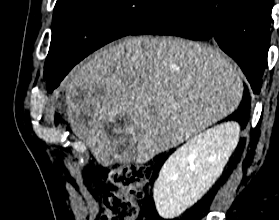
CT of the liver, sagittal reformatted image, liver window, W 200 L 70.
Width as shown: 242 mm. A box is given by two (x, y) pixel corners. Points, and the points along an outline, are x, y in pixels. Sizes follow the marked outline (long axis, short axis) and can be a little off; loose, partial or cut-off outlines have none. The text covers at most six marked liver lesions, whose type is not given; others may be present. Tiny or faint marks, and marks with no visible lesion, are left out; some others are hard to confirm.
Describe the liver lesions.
This plane shows two marked liver lesions. (1) Large hypoattenuating lesion, in the right liver lobe, at (124, 134). (2) Hypoattenuating lesion, in the right liver lobe, at (143, 47). This plane passes near its edge.
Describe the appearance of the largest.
Lesion 1 is hypoattenuating to the liver parenchyma by about 20 HU (60 versus 80 HU). Its outline is notched, as when neighboring lesions touch.